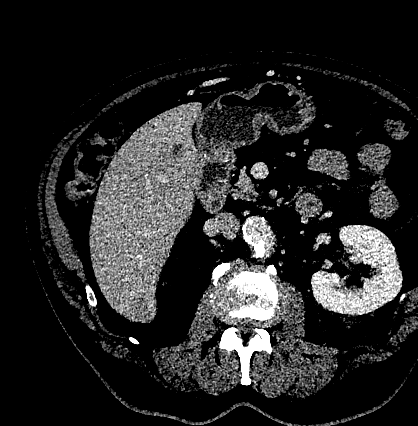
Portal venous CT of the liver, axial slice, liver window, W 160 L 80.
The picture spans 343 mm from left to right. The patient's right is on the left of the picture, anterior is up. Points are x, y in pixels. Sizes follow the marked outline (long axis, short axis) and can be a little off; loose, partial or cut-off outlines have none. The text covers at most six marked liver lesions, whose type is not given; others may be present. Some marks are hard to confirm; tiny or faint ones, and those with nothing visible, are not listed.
Description: Two focal liver lesions are marked on this slice. (1) Mildly hypoattenuating lesion, in the right lobe, posteriorly, at (141, 306). It is larger on the slices above. (2) Ovoid hypoattenuating lesion in the liver, at (176, 150). It is larger on the slices below. Lesion 1 is hypoattenuating to the liver parenchyma by about 15 HU (75 versus 90 HU).
Impression: Multiple liver lesions.